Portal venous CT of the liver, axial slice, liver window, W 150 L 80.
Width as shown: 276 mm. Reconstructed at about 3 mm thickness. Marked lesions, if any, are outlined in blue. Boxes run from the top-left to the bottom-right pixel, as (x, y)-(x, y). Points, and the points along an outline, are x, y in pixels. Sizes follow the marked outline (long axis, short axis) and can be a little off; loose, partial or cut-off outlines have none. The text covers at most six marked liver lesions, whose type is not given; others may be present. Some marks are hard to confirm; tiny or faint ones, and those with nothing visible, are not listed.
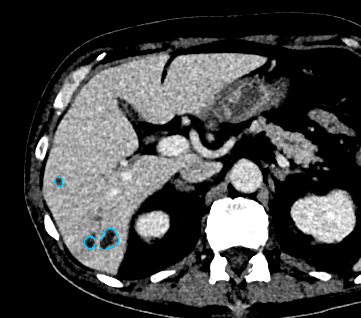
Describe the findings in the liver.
This slice shows three marked liver lesions. (1) Ovoid hypoattenuating lesion, 1.6 x 1.2 cm, in the right lobe, posteriorly, at (109, 238). (2) 0.8 cm hypoattenuating focal lesion in the right lobe, toward the back, at (89, 242). (3) Hypoattenuating focal lesion, 0.7 cm, in the right hepatic lobe, at (58, 181). Lesion 3 is too small to characterize.
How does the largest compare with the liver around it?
Lesion 1 is hypoattenuating to the liver parenchyma by about 80 HU (20 versus 100 HU). It is well defined.